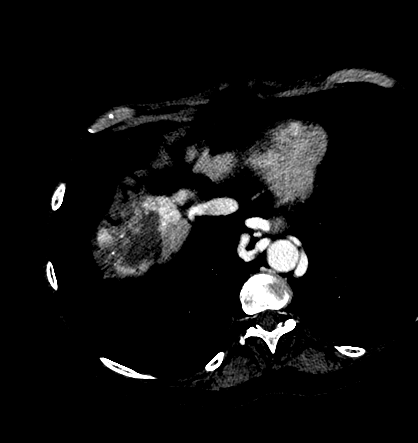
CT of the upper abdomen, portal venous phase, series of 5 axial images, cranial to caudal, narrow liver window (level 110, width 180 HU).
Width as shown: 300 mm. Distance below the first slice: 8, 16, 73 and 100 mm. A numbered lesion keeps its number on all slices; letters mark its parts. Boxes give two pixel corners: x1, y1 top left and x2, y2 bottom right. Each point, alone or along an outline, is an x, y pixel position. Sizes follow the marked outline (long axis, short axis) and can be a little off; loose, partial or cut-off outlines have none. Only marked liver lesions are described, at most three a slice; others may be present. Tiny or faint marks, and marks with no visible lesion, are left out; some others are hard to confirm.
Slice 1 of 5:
(1) This slice shows a lesion in the right hepatic lobe. It enhances only in part, measuring from about 30 to 95 HU. Position: (140, 243).
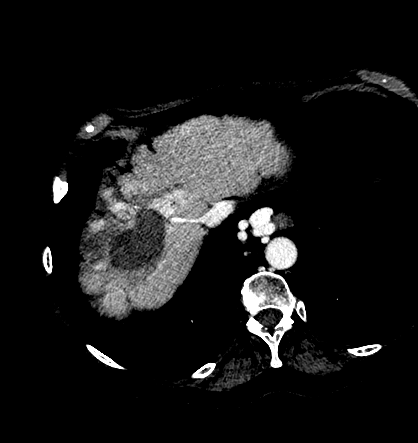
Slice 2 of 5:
(1) This slice shows a large poorly enhancing, hypoattenuating lesion in the right hepatic lobe. Its attenuation is about 55 HU; the adjacent liver is about 115 HU. Position: (140, 246).
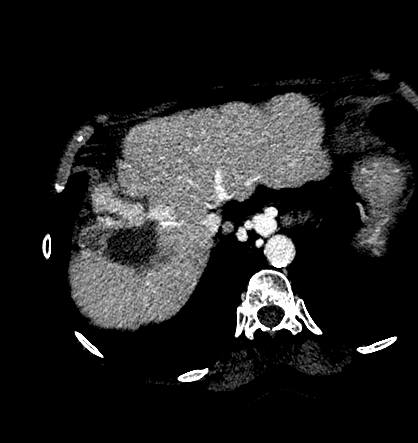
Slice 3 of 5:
(1) A hypoattenuating, poorly enhancing mass is seen in the right lobe. It measures about 45 HU against about 115 HU in the liver around it. Location on the image: (137, 247).
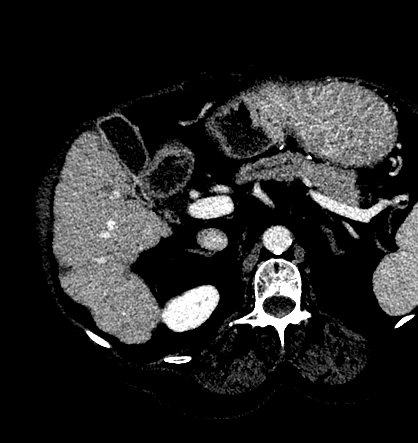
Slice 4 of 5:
(2) Hypoattenuating focal lesion in the right hepatic lobe. Location on the image: (65, 270).
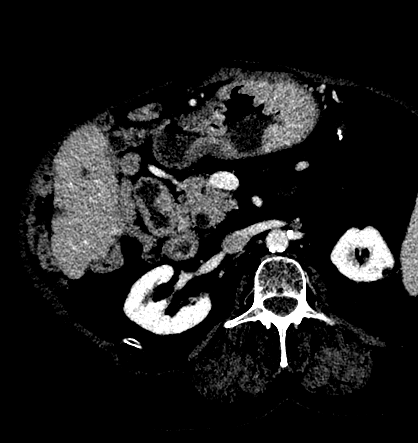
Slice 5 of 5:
(3) Hypoattenuating lesion in the right lobe, about 0.6 cm. At this size it is too small to characterize. Position: x1=81 y1=168 x2=88 y2=175.
IMPRESSION: Three marked liver lesions are seen on these slices in the right lobe.